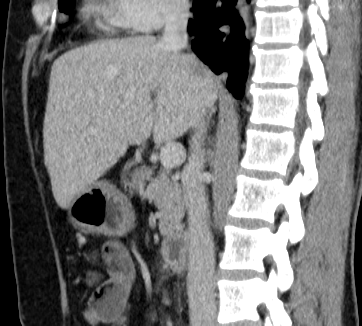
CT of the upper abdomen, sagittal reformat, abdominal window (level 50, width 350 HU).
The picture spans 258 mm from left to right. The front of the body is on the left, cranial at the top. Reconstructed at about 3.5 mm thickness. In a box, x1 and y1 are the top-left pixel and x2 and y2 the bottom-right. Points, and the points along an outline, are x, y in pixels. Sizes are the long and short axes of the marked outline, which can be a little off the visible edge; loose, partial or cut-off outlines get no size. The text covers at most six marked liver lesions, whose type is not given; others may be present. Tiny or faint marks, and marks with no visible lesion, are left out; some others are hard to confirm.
On this image: A hypoattenuating lesion is seen in the liver, subcapsular; it measures about 13 x 10 mm on this plane. It measures about 55 HU against about 95 HU in the liver around it. It lies within x1=190 y1=62 x2=206 y2=78.
Summary: Hypoattenuating lesion, 1.3 cm, in the liver.